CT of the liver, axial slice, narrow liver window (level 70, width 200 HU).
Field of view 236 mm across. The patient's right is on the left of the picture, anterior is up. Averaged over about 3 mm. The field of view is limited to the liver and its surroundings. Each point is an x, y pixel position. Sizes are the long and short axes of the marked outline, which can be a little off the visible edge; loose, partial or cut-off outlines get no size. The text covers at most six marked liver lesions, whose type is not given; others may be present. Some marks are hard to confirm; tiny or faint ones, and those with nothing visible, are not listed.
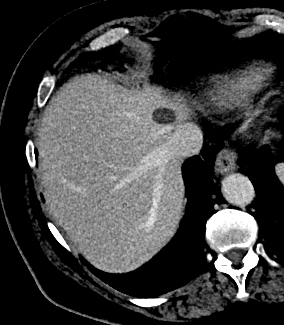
Description: There is a hypoattenuating focal lesion in the liver, measuring about 20 by 13 mm. It measures about 20 HU against about 85 HU in the liver around it. It is well circumscribed.
Impression: Hypoattenuating focal lesion in the liver, up to 2.0 cm here.